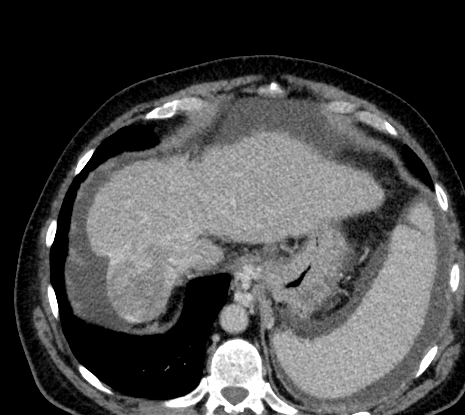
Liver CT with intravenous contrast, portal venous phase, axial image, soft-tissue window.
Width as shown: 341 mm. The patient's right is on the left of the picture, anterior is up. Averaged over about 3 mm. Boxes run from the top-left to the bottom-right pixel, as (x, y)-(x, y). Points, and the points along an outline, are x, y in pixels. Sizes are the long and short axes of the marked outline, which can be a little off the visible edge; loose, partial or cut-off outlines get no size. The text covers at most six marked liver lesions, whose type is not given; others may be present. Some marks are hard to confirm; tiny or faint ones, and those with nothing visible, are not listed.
On this image: An ovoid hypoattenuating lesion is seen mainly in the right lobe, abutting the liver capsule; it measures about 58 by 44 mm on this slice. Its attenuation is about 80 HU; the adjacent liver is about 115 HU. Its outline runs through (149, 247) (159, 248) (166, 256) (168, 264) (166, 280) (167, 289) (165, 297) (162, 301) (162, 306) (155, 315) (144, 322) (132, 322) (124, 318) (117, 311) (115, 302) (110, 298) (107, 291) (108, 278) (112, 268) (116, 264) (126, 260) (133, 260) (141, 252).
Conclusion: Ovoid hypoattenuating lesion, 5.8 cm, mainly in the right lobe.